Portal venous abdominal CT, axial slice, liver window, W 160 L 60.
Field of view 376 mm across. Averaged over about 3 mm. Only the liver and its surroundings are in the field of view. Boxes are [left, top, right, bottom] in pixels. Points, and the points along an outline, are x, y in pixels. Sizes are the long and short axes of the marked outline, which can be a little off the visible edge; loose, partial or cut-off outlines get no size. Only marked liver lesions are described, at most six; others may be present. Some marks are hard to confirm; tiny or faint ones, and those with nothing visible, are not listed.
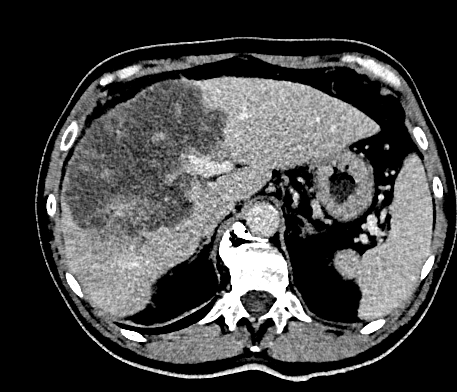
This slice shows a hypoattenuating, poorly enhancing mass lesion mostly in the right hepatic lobe, about 152 x 108 mm. It measures about 35 HU against about 80 HU in the liver around it. It lies within [64, 80, 225, 236].